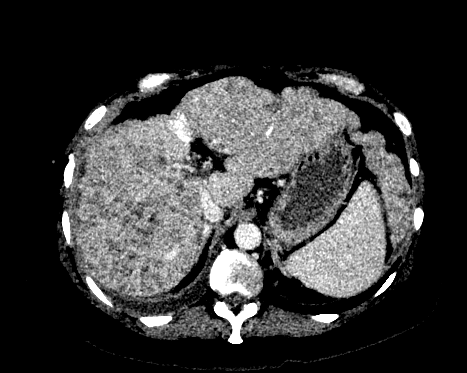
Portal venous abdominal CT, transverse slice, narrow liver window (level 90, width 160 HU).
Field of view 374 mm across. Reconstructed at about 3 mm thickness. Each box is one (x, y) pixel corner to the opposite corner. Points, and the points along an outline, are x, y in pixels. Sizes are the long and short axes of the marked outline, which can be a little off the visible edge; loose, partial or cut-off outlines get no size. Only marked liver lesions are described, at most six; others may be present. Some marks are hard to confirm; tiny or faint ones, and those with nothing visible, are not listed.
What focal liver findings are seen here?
This slice shows at least four marked areas, which belong to at least two liver lesions. (1a) Large heterogeneously enhancing part, in the right hepatic lobe, at (111, 227). (1b) Faintly hypoattenuating part mostly in the right hepatic lobe, at (140, 156). (1c) Hypoattenuating part in the liver, at (178, 185). (2) Hypoattenuating lesion in the left hepatic lobe, at (231, 85).
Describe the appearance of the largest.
Part 1a could be a cluster of lesions or two adjacent lesions that have merged.